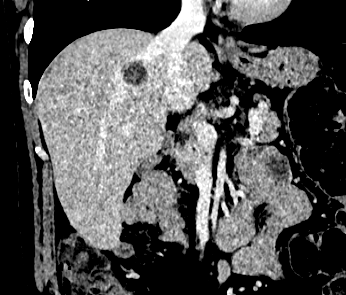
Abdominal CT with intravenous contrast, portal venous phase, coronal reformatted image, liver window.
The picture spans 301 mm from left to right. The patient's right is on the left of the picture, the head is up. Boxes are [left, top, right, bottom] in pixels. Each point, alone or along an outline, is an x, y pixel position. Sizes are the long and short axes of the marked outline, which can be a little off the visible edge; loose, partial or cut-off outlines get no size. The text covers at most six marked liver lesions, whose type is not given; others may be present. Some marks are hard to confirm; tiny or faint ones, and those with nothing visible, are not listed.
Rounded hypoattenuating lesion in the right lobe, about 21 x 19 mm. It is hypoattenuating to the liver parenchyma by about 75 HU (35 versus 110 HU). Its margin is well defined. Its edge follows 134,63 140,64 145,70 145,78 142,82 137,84 127,82 124,77 123,71 128,65.